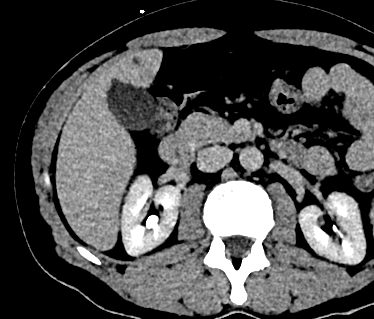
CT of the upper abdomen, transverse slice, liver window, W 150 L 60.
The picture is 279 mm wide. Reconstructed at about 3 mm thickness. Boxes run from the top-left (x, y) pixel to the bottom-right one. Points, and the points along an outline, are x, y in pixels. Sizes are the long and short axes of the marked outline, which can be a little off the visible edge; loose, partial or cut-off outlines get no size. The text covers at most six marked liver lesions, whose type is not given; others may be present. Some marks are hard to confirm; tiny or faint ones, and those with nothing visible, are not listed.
There is a hypoattenuating focal lesion in the liver. It is larger on the slices below. It lies at (136, 61).